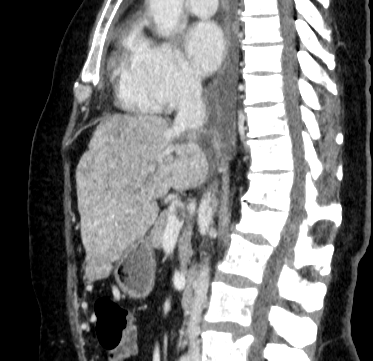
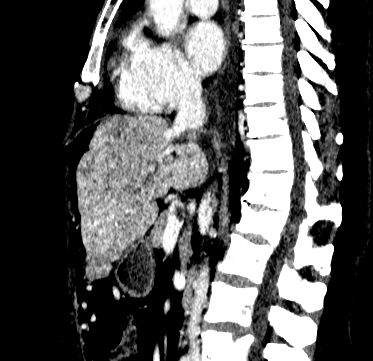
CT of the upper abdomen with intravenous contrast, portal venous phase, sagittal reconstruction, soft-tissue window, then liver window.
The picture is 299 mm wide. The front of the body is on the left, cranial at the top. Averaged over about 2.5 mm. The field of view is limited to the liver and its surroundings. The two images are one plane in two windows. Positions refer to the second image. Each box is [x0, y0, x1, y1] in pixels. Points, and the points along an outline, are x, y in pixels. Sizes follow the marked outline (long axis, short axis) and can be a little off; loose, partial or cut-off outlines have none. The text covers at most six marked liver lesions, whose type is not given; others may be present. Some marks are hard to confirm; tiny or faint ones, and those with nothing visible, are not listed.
Description: At least three marked liver lesions are seen on this plane. (1) Hypoattenuating lesion, in the left lobe, at (98, 259). (2) Hypoattenuating lesion in the left hepatic lobe, at (84, 173). (3) Hypoattenuating lesion, in the left hepatic lobe, at (115, 134). This plane passes near its edge. Lesion 1's attenuation is about 85 HU; the adjacent liver is about 105 HU.
Impression: Multiple liver lesions in the left lobe. All are hypoattenuating to the liver.